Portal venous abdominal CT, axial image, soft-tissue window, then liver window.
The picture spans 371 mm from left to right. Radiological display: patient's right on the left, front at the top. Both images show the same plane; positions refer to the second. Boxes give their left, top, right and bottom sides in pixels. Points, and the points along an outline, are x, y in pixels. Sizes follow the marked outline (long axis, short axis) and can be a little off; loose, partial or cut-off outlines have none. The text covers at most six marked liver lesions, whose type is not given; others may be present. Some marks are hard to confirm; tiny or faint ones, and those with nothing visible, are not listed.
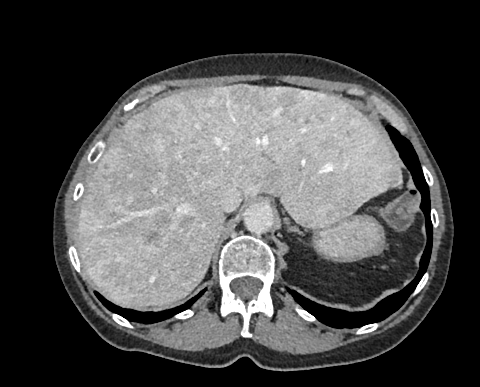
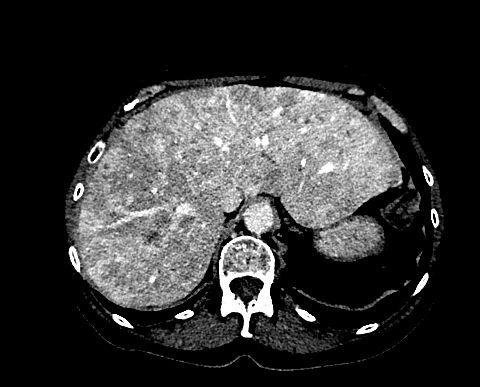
- Findings: There are at least seven marked areas on this slice; they are parts of at least six liver lesions. (1a) Hypoattenuating part in the left liver lobe, at (239, 95). (1b) Hypoattenuating part, 1.9 x 1.5 cm, in the left lobe, outline (282, 91) (292, 91) (295, 93) (296, 96) (296, 103) (286, 110) (276, 107) (274, 105) (276, 97). (2) 1.6 x 1.4 cm hypoattenuating focal lesion in the right hepatic lobe, outline (159, 209) (165, 209) (171, 214) (171, 222) (163, 228) (157, 227) (154, 222) (154, 214). (3) Rounded hypoattenuating focal lesion, 1.3 x 1.2 cm, in the liver, outline (268, 168) (274, 168) (279, 172) (278, 179) (270, 184) (267, 183) (264, 179) (264, 173). (4) Hypoattenuating lesion, 1.3 x 1.0 cm, in the left lobe, outline (329, 137) (334, 140) (335, 147) (331, 149) (322, 149) (320, 147) (320, 142) (325, 138). (5) 1.1 x 0.9 cm hypoattenuating lesion in the right hepatic lobe, outline (185, 216) (192, 218) (192, 223) (187, 227) (183, 227) (180, 224) (181, 219).
- Appearance: Part 1a is hypoattenuating to the liver parenchyma by about 20 HU (110 versus 130 HU).
- Impression: Multiple liver lesions in both lobes. All are hypoattenuating to the liver.